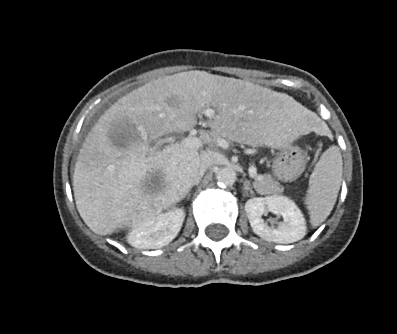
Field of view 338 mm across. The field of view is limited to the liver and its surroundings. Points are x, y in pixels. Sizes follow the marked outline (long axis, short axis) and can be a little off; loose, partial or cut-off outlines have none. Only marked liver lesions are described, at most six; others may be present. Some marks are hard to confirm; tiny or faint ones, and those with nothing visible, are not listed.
Portal venous liver CT, transverse slice, soft-tissue window, W 400 L 40.
On this image: Three focal liver lesions are marked on this slice. (1) Hypoattenuating, poorly enhancing lesion, 29 x 27 mm, in the right lobe, at (123, 133). (2) Poorly enhancing, hypoattenuating focal lesion, 28 x 23 mm, in the right hepatic lobe, at (154, 183). (3) Ovoid hypoattenuating focal lesion, in the liver, at (172, 101). This slice passes near its lower end. Lesion 1's attenuation is about 50 HU; the adjacent liver is about 100 HU.
Summary: Three liver lesions, the largest 2.9 cm on this slice. All are hypoattenuating to the liver.